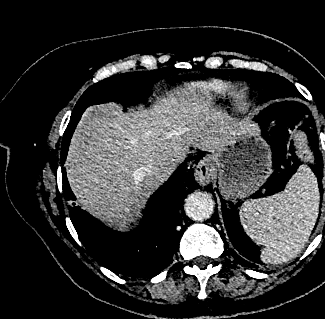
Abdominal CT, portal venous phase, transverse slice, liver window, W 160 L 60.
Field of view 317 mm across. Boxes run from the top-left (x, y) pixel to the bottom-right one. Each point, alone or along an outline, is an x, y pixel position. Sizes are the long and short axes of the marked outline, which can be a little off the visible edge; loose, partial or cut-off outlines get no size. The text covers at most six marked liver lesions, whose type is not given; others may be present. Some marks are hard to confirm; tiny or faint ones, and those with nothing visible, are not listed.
On this image: A faintly hypoattenuating lesion is seen in the right hepatic lobe, anteriorly. It is larger on the slices below. Location on the image: (101, 113).
IMPRESSION: Faintly hypoattenuating lesion in the right hepatic lobe.